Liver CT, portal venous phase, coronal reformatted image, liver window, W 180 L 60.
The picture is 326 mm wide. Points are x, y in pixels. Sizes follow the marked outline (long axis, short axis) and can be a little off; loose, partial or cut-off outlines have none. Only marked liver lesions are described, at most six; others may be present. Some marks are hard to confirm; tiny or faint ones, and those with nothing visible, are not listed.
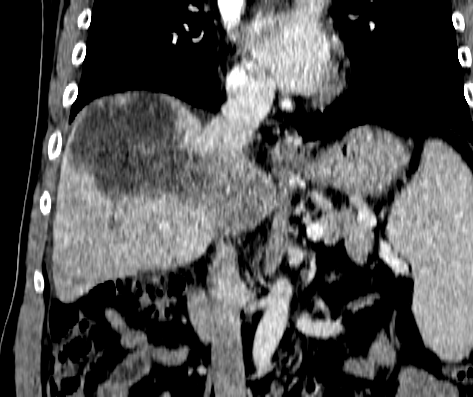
On this image: One marked liver lesion appears as at least two separate parts on this plane. (1a) Large hypoattenuating part mainly in the right lobe, subcapsular, at (133, 147). (1b) Hypoattenuating part in the right liver lobe, at (114, 224). Part 1a's attenuation is about 30 HU; the adjacent liver is about 85 HU. It is partially enhancing, ranging from about 5 to 70 HU. It may consist of adjoining lesions.